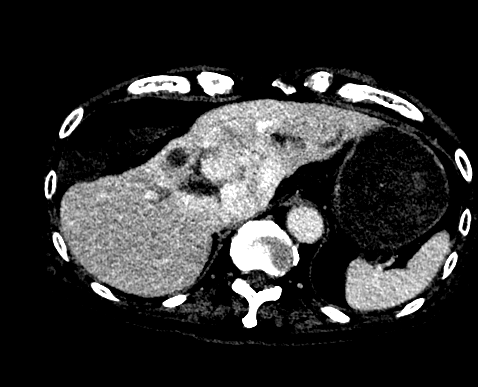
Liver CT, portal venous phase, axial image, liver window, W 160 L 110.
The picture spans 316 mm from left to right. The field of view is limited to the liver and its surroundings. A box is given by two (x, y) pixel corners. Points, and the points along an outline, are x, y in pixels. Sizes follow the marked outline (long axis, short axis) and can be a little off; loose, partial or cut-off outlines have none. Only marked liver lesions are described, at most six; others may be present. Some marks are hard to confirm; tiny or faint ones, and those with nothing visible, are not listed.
Description: This slice shows a large lesion with heterogeneous contrast enhancement in the liver. It ranges from about 50 to 180 HU. It lies at (229, 167).
Conclusion: Large lesion with heterogeneous contrast enhancement in the liver on this slice.